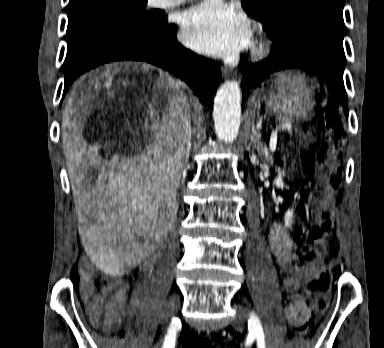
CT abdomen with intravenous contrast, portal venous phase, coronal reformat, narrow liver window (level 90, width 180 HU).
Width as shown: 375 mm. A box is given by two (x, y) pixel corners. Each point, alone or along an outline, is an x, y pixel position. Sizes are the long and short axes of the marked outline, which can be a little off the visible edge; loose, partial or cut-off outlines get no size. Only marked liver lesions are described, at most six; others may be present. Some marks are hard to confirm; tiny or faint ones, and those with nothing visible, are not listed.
- Findings: Four marked liver lesions are seen on this plane. (1) Large hypoattenuating mass lesion, in the right liver lobe, abutting the liver capsule, at (130, 112). (2) Hypoattenuating lesion in the right lobe, at (90, 177). (3) Hypoattenuating lesion, in the right hepatic lobe, at (96, 221). (4) Poorly enhancing, hypoattenuating focal lesion, in the right lobe, at (140, 240). Only its margin lies in this plane.
- Appearance: Lesion 1's attenuation is about 45 HU; the adjacent liver is about 90 HU. It enhances only in part, measuring from about 20 to 90 HU.
- Impression: Four liver lesions in the right lobe on this plane. All are hypoattenuating to the liver.